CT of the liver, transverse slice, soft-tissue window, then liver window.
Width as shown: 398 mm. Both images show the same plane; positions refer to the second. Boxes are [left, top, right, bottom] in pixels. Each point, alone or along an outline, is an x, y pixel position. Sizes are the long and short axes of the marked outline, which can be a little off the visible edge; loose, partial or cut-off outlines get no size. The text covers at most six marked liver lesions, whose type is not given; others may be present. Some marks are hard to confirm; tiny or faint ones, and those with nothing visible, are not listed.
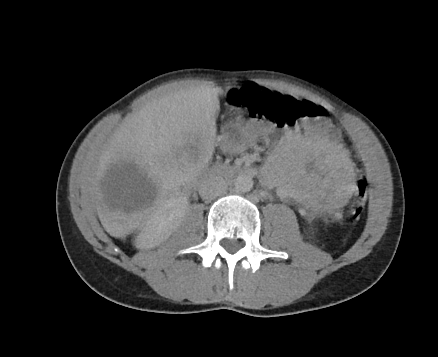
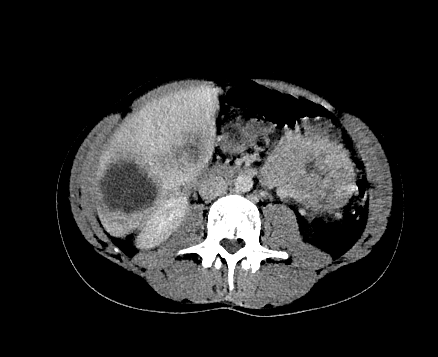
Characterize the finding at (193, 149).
Hypoattenuating lesion in the liver. This slice passes near its upper end. It measures about 55 HU against about 75 HU in the liver around it.
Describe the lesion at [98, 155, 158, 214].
Hypoattenuating lesion in the right liver lobe, about 5.6 x 5.3 cm. Its attenuation is about 25 HU; the adjacent liver is about 70 HU.